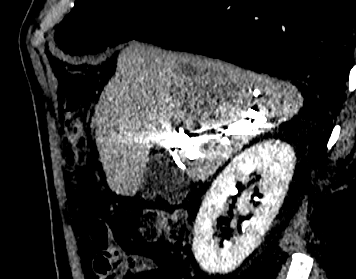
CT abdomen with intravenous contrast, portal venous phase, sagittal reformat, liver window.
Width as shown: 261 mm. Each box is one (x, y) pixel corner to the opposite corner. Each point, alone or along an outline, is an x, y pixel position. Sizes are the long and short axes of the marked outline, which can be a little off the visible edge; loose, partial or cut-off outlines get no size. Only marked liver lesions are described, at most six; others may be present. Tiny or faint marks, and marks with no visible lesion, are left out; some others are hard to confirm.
{"findings": "A slightly hypoattenuating lesion is seen in the right liver lobe.", "appearance": "Its attenuation is about 60 HU; the adjacent liver is about 75 HU. It may consist of adjoining lesions.", "position": "(190, 96).", "impression": "Slightly hypoattenuating lesion in the right liver lobe."}